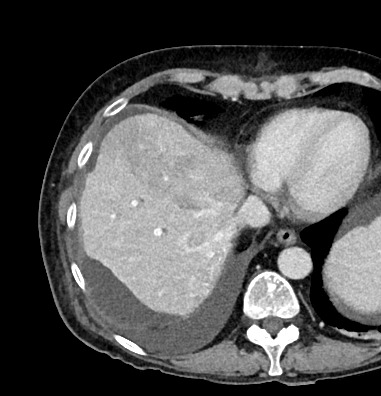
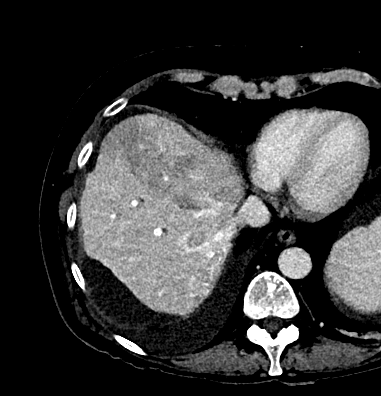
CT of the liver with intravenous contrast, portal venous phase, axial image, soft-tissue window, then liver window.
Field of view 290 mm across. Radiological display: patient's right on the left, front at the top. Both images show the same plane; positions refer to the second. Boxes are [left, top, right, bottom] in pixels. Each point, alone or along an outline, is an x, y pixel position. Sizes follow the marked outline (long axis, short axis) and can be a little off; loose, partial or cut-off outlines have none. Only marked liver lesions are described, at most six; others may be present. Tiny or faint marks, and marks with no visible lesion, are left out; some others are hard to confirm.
Two marked liver lesions are seen on this slice. (1) Large mildly hypoattenuating lesion mostly in the right hepatic lobe, at (147, 150). (2) Hypoattenuating lesion in the right hepatic lobe, at (192, 241). This slice passes near its upper end. Lesion 1's attenuation is about 110 HU; the adjacent liver is about 125 HU.